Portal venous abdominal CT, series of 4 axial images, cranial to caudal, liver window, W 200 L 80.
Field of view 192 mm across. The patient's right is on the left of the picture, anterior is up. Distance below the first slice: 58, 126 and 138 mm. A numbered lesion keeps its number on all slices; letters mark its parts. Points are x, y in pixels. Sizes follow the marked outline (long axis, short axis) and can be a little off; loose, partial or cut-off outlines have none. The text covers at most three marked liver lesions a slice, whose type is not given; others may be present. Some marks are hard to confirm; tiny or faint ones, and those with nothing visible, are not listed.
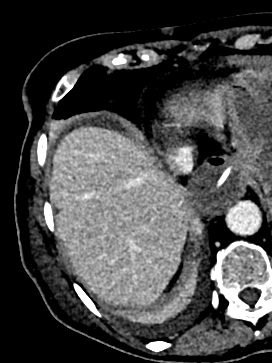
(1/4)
No liver lesion is outlined on this slice. Liver attenuation is about 100 HU.
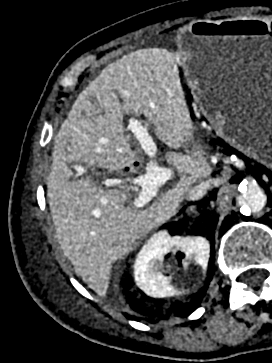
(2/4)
(1) Hypoattenuating focal lesion in the right hepatic lobe, anteriorly. It lies at (92, 98).
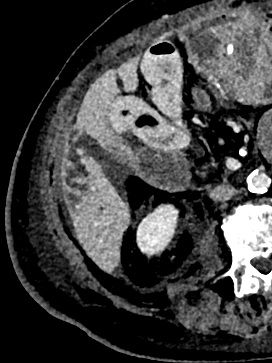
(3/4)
(2) A hypoattenuating mass is seen in the right liver lobe; it measures about 41 by 18 mm on this slice. It is hypoattenuating to the liver parenchyma by about 50 HU (50 versus 100 HU). It is partially enhancing, ranging from about 20 to 100 HU.
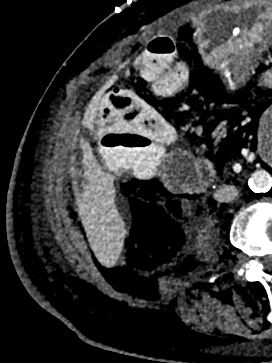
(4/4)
(2) There is a hypoattenuating, poorly enhancing mass in the right liver lobe. It measures about 55 HU against about 95 HU in the liver around it. Position: (81, 157).
Summary: These slices show two marked liver lesions in the right lobe.